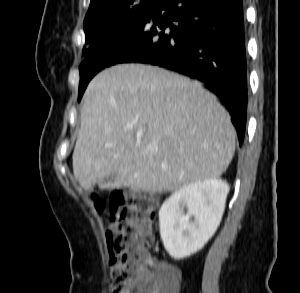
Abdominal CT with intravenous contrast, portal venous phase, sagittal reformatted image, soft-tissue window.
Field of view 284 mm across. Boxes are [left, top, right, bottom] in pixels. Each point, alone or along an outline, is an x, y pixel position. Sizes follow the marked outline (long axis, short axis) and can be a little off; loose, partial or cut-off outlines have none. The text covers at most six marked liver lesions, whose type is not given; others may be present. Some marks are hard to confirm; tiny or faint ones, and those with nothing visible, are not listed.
Hypoattenuating, poorly enhancing lesion in the right liver lobe, anteriorly. Its attenuation is about 60 HU; the adjacent liver is about 100 HU. Location on the image: (113, 177).